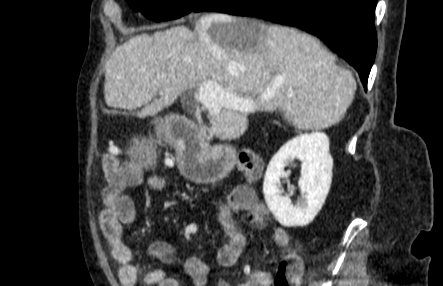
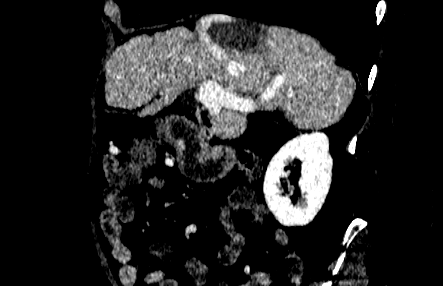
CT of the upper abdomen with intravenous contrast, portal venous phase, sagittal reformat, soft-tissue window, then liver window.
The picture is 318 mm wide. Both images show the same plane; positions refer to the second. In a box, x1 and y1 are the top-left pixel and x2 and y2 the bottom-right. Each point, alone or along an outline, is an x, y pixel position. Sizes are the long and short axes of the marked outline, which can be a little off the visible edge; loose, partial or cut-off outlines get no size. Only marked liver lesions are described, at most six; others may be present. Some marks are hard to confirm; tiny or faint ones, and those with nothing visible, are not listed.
Findings: This plane shows an oval poorly enhancing, hypoattenuating lesion in the right liver lobe, subcapsular, about 4.2 x 2.5 cm. It measures about 50 HU against about 120 HU in the liver around it. Its margin is well defined. It lies within x1=209 y1=18 x2=266 y2=52.
Conclusion: Oval poorly enhancing, hypoattenuating lesion in the right liver lobe, 4.2 cm on this plane.